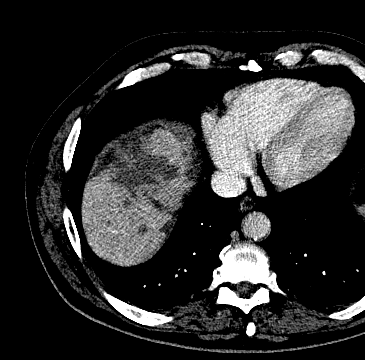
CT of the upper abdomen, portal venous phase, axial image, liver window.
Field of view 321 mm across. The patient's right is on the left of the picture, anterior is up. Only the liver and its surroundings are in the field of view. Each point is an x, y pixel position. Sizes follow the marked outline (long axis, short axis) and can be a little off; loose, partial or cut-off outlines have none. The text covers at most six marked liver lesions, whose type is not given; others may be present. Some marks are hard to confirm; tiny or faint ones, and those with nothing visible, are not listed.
{"findings": "Four marked liver lesions are seen on this slice. (1) Large poorly enhancing, hypoattenuating lesion mainly in the right lobe, at (135, 167). (2) Hypoattenuating focal lesion in the liver, abutting the liver capsule, at (192, 172). (3) Poorly enhancing, hypoattenuating focal lesion, 10 by 10 mm, in the right lobe, toward the back, at (142, 229). (4) Hypoattenuating lesion, in the right hepatic lobe, subcapsular, at (168, 226).", "appearance": "Lesion 1's attenuation is about 45 HU; the adjacent liver is about 85 HU. Its outline is notched, as when neighboring lesions touch.", "impression": "Multiple liver lesions. All are hypoattenuating to the liver."}